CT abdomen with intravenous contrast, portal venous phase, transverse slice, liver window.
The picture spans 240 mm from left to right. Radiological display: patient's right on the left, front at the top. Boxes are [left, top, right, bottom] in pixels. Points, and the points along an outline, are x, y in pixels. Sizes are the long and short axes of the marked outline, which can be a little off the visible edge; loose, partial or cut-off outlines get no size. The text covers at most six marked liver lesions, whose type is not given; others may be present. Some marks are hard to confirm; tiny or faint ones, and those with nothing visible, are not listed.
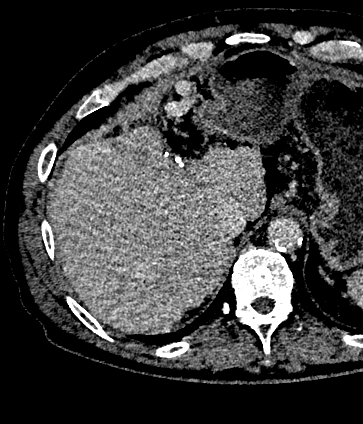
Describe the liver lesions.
No liver lesion is outlined on this slice. Liver attenuation is about 95 HU.